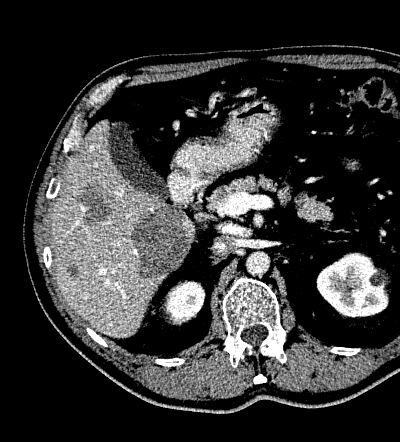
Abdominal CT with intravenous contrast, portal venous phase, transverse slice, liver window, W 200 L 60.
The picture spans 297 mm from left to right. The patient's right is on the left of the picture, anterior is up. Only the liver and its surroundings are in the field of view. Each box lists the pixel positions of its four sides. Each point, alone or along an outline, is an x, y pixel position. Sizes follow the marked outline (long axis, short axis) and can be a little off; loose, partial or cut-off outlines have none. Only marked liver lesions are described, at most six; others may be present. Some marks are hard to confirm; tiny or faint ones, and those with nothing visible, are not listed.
- Findings: Three marked liver lesions are seen on this slice. (1) 5.5 x 4.3 cm poorly enhancing, hypoattenuating lesion mostly in the right hepatic lobe, abutting the liver capsule, outline (162, 207) (174, 211) (184, 218) (185, 225) (190, 237) (189, 246) (181, 262) (175, 268) (161, 275) (143, 277) (139, 274) (139, 256) (137, 249) (131, 239) (131, 234) (140, 217) (144, 213) (154, 211). (2) 3.1 x 2.6 cm rounded hypoattenuating, poorly enhancing mass in the right hepatic lobe, outline (92, 183) (100, 185) (112, 196) (112, 211) (106, 220) (94, 224) (88, 224) (83, 219) (84, 208) (78, 200) (78, 196) (87, 184). (3) 0.9 x 0.7 cm hypoattenuating lesion in the right liver lobe, outline (71, 266) (77, 268) (78, 273) (76, 276) (72, 276) (68, 271) (68, 268).
- Appearance: Lesion 1 is hypoattenuating to the liver parenchyma by about 35 HU (50 versus 85 HU).
- Impression: Multiple liver lesions in the right lobe, up to 5.5 cm here. All are hypoattenuating to the liver.